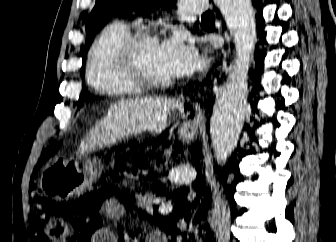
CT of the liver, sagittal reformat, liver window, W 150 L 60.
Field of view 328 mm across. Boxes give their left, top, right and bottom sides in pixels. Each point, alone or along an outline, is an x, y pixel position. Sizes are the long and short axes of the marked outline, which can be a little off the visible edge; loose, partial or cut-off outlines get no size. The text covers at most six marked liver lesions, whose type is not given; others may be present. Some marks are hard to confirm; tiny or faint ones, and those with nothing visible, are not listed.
Hypoattenuating lesion in the liver, about 16 by 10 mm. It is hypoattenuating to the liver parenchyma by about 50 HU (30 versus 80 HU). Position: left=167, top=109, right=179, bottom=122.